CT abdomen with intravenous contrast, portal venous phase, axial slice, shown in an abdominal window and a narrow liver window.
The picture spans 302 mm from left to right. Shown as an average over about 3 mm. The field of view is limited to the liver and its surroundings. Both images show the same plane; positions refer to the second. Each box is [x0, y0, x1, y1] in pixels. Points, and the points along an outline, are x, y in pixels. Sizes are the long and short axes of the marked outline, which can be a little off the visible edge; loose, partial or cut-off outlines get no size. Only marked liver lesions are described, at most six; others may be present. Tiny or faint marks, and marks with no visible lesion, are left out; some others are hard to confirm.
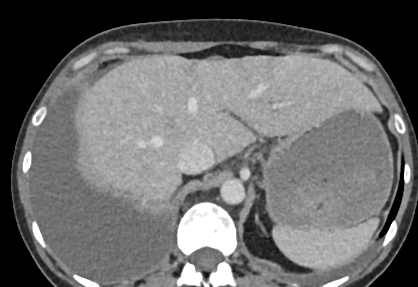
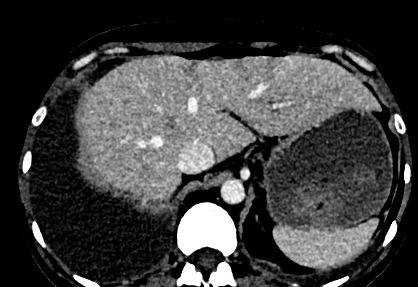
Findings: A hypoattenuating lesion is seen in the left liver lobe. It measures about 75 HU against about 100 HU in the liver around it. It lies at (190, 68).
Conclusion: Hypoattenuating lesion in the left liver lobe on this slice.